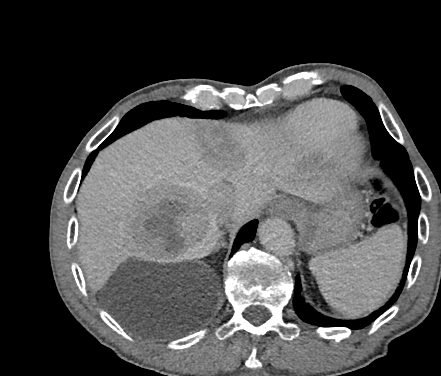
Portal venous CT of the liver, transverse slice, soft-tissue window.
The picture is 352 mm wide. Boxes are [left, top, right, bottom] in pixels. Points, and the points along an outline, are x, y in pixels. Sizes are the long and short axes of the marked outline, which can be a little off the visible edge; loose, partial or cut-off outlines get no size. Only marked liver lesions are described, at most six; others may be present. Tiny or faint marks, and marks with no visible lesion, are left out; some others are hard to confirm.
Description: Two focal liver lesions are marked on this slice. (1) Hypoattenuating lesion, 66 by 59 mm, mainly in the right lobe, within [128, 185, 209, 258]. (2) Ovoid hypoattenuating lesion, mostly in the left hepatic lobe, at (218, 144). This slice passes near its upper end. Lesion 1 measures about 65 HU against about 100 HU in the liver around it. It is partially enhancing, ranging from about 30 to 90 HU.
Impression: Multiple liver lesions in both lobes, up to 6.6 cm here.